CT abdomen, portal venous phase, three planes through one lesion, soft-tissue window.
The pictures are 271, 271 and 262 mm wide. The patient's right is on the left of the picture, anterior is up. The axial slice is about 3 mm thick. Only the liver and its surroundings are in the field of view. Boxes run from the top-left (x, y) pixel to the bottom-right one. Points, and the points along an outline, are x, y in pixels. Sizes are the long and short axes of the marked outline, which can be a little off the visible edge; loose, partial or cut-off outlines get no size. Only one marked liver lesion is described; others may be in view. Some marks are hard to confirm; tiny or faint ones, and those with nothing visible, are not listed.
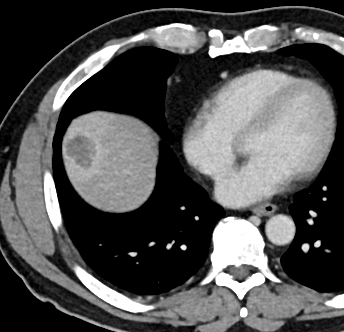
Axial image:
There is a round poorly enhancing, hypoattenuating focal lesion in the right liver lobe, measuring about 2.7 x 2.3 cm. It measures about 50 HU against about 105 HU in the liver around it. It is well circumscribed. Its edge follows 77,135 86,137 93,144 94,153 91,157 91,162 88,167 84,167 77,163 74,158 66,152 67,141.
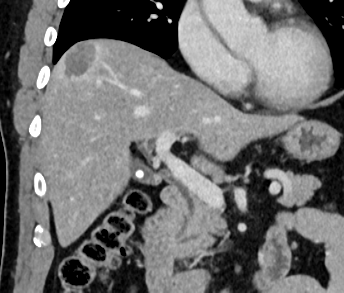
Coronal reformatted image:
3.2 x 2.1 cm. Its edge follows 80,43 91,44 94,48 93,59 84,73 79,75 66,75 66,54 77,44.
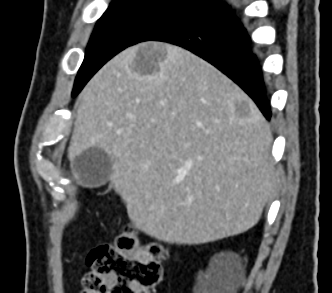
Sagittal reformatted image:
3.2 x 2.4 cm. Its edge follows 147,43 159,44 160,46 163,46 166,49 166,55 164,59 158,63 157,71 155,71 152,74 143,75 132,69 132,63 139,47 144,46.
Conclusion: The lesion is 2.4 x 3.2 x 2.7 cm in extent (transverse x anteroposterior x craniocaudal), about 8.1 mL.